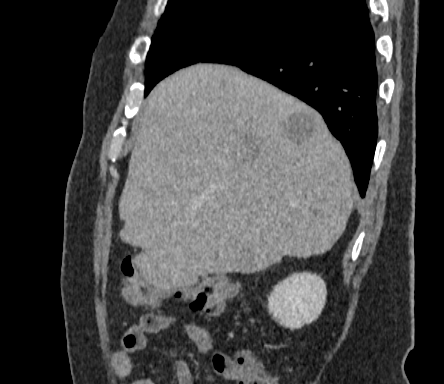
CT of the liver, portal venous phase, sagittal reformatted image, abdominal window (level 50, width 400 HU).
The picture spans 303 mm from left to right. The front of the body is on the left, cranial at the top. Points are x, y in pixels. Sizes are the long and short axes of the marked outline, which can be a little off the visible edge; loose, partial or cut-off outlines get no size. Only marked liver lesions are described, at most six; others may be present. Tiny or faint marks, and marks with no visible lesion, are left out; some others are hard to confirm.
Description: This plane shows at least three marked liver lesions. (1) 2.4 x 2.3 cm rounded poorly enhancing, hypoattenuating lesion in the right lobe, posteriorly, at (301, 125). (2) Hypoattenuating lesion, in the right hepatic lobe, at (247, 147). (3) Hypoattenuating focal lesion in the right hepatic lobe, at (247, 258). Lesion 1's attenuation is about 50 HU; the adjacent liver is about 85 HU.
Conclusion: Multiple liver lesions in the right lobe. All are hypoattenuating to the liver.